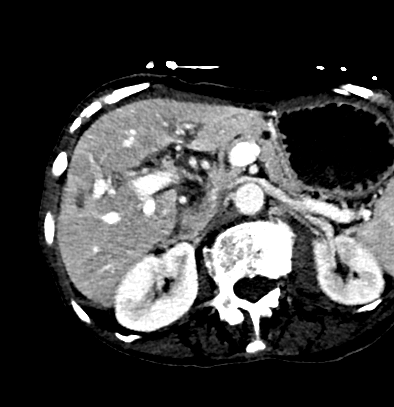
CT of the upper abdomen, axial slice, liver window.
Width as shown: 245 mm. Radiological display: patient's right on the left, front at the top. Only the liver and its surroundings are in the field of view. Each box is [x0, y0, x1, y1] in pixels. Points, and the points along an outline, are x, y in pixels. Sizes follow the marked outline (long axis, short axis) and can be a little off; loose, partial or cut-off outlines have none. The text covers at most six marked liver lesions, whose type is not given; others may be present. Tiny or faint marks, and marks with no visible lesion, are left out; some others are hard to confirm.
FINDINGS: There is an ovoid hypoattenuating lesion in the liver, measuring about 10 by 8 mm. Its attenuation is about 90 HU; the adjacent liver is about 140 HU. Its outline runs through 79,193 83,193 86,199 81,208 79,208 74,201 75,196.
Impression: Ovoid hypoattenuating lesion in the liver, up to 1.0 cm here.